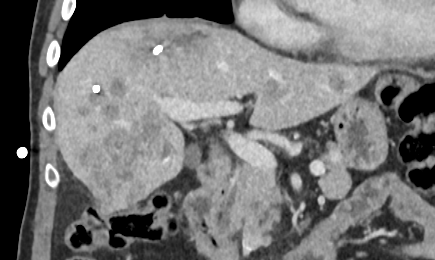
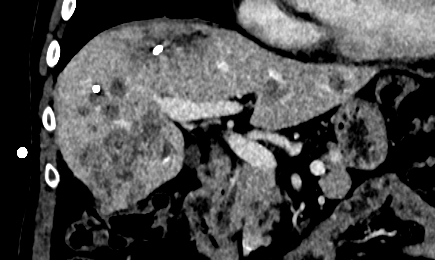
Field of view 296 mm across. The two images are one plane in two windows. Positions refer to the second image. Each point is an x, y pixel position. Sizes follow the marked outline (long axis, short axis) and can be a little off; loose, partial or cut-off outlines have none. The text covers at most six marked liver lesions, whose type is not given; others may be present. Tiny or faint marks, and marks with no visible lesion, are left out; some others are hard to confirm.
Portal venous liver CT, coronal reconstruction, shown in an abdominal window and a narrow liver window.
Findings: This plane shows five marked areas, which belong to four liver lesions. (1a) Hypoattenuating part, 80 x 65 mm overall, in the right hepatic lobe, at (113, 166). (2) Hypoattenuating mass in the liver, at (179, 41). (3) Rounded hypoattenuating focal lesion, 16 x 14 mm, in the liver, at (272, 91). (1b) Rounded hypoattenuating, poorly enhancing part, 13 x 12 mm, in the right lobe, at (118, 88). (4) Hypoattenuating focal lesion, 14 x 11 mm, in the left hepatic lobe, at (336, 80). Part 1a is hypoattenuating to the liver parenchyma by about 35 HU (80 versus 115 HU). It enhances unevenly, from about 50 to 110 HU. Its outline is notched, as when neighboring lesions touch.
Summary: Multiple liver lesions in both lobes. All are hypoattenuating to the liver.